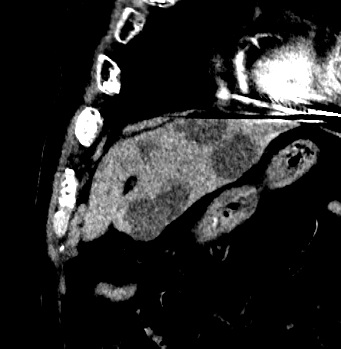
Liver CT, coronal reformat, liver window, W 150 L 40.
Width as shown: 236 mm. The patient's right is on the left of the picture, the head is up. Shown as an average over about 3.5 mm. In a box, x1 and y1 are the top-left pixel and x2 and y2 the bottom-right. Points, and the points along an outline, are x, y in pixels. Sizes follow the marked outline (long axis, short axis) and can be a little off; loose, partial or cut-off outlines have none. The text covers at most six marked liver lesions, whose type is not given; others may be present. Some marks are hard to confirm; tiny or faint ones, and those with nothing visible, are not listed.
{"findings": "This plane shows three marked areas, which belong to two liver lesions. (1a) Lobulated hypoattenuating part mainly in the left lobe, subcapsular, 6.2 x 3.4 cm overall, outline 189,121 217,121 228,132 247,133 251,136 252,142 256,146 256,160 237,177 219,177 215,173 212,164 214,146 192,144 188,138 184,138 182,131 173,130 176,124 185,124. (1b) Hypoattenuating part in the liver, 5.3 x 3.0 cm overall, within x1=124 y1=183 x2=189 y2=241. (2) 1.4 x 1.2 cm hypoattenuating lesion in the liver, within x1=138 y1=140 x2=155 y2=158.", "appearance": "Part 1a's attenuation is about 10 HU; the adjacent liver is about 45 HU. Its outline is notched, as when neighboring lesions touch.", "impression": "Multiple liver lesions, up to 6.2 cm here. All are hypoattenuating to the liver."}